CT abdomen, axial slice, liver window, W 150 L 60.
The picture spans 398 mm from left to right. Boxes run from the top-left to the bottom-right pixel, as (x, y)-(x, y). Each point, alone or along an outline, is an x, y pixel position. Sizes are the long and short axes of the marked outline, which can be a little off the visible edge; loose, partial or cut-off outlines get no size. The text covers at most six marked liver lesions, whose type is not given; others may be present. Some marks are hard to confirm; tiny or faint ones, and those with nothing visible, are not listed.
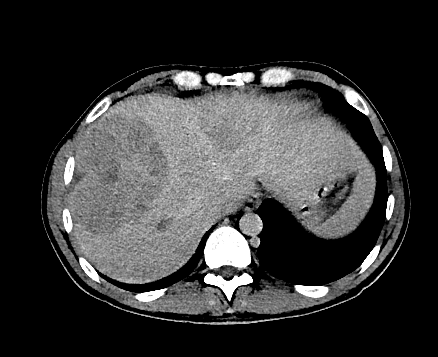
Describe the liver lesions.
Three marked liver lesions are seen on this slice. (1) Slightly hypoattenuating mass lesion, 115 by 85 mm, mainly in the right lobe, within (72, 112)-(168, 234). (2) Lobulated nearly isoattenuating mass lesion in the left hepatic lobe, at (227, 130). (3) Oval hypoattenuating focal lesion, 15 by 10 mm, in the right lobe, within (156, 219)-(170, 231).
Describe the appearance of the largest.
Lesion 1's attenuation is about 60 HU; the adjacent liver is about 75 HU.